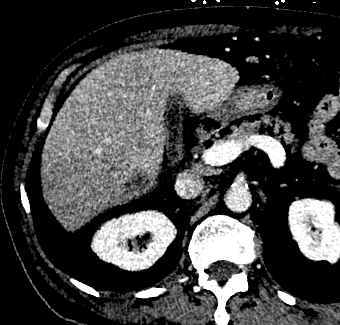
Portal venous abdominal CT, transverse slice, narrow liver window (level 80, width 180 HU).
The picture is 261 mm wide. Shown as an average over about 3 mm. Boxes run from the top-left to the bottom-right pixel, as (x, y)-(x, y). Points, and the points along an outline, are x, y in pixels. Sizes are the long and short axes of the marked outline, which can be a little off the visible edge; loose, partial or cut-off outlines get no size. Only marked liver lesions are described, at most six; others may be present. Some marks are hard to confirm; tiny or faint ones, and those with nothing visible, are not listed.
Description: There is an oval hypoattenuating, poorly enhancing focal lesion in the right liver lobe. It is larger on the slices above. It measures about 45 HU against about 85 HU in the liver around it. It lies at (140, 182).
IMPRESSION: Oval hypoattenuating, poorly enhancing focal lesion in the right liver lobe.